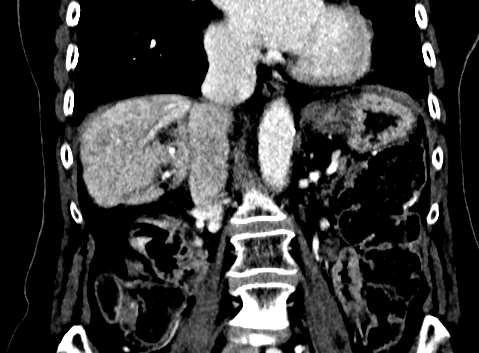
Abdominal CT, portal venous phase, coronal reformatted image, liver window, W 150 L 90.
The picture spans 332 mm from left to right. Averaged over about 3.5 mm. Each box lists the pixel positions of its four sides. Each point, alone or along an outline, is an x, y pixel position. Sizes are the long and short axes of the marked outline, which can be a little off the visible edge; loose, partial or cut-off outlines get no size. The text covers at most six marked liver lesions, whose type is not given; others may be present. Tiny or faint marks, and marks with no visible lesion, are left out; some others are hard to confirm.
Round hypoattenuating lesion in the right hepatic lobe, about 1.4 x 1.2 cm. It measures about 35 HU against about 100 HU in the liver around it. It lies within left=157, top=127, right=173, bottom=143.